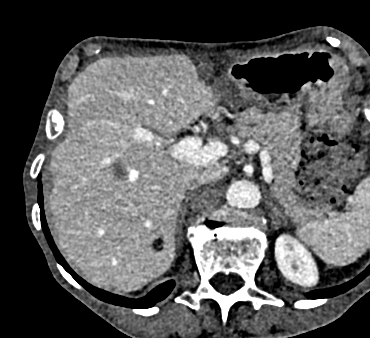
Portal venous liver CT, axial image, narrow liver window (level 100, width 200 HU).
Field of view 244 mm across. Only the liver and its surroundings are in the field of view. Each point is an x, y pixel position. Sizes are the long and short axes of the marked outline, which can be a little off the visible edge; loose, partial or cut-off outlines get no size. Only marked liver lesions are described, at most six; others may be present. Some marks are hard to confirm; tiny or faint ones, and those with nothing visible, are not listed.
Description: Two focal liver lesions are marked on this slice. (1) 9 x 7 mm hypoattenuating lesion in the right lobe, toward the back, at (157, 244). (2) Hypoattenuating focal lesion, in the right hepatic lobe, at (119, 172). This slice passes near its upper end. At this size, lesion 1 is too small to characterize.
Impression: Multiple liver lesions in the right lobe, up to 9 mm here.